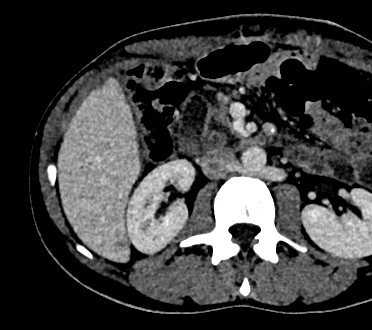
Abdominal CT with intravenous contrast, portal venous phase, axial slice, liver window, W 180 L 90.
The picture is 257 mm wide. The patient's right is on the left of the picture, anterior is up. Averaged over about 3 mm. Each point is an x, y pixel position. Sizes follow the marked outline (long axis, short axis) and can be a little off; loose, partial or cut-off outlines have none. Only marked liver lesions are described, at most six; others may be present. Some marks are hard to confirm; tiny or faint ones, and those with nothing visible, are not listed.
Hypoattenuating focal lesion in the right hepatic lobe, posteriorly, about 9 by 7 mm. Location on the image: (121, 244).